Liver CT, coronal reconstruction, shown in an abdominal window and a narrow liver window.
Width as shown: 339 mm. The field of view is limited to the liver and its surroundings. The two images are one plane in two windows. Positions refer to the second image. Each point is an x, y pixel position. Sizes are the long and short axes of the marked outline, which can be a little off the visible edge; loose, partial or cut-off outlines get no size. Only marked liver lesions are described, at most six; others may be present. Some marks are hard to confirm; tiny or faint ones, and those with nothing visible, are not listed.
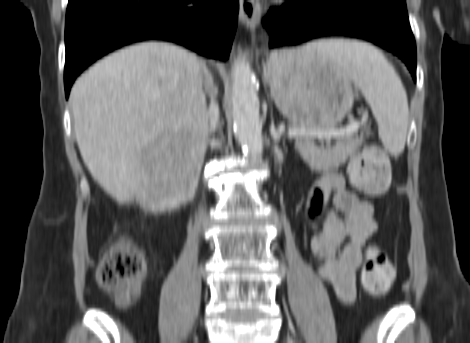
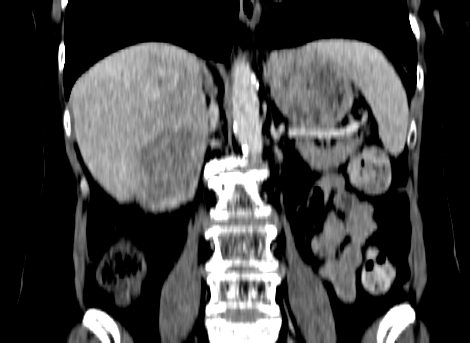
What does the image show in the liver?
A hypoattenuating lesion is seen mostly in the right hepatic lobe; it measures about 63 x 45 mm on this plane.
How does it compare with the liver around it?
Its attenuation is about 75 HU; the adjacent liver is about 100 HU.